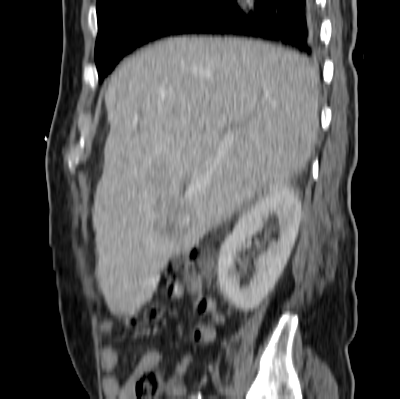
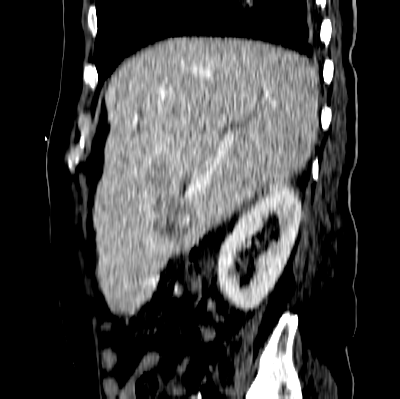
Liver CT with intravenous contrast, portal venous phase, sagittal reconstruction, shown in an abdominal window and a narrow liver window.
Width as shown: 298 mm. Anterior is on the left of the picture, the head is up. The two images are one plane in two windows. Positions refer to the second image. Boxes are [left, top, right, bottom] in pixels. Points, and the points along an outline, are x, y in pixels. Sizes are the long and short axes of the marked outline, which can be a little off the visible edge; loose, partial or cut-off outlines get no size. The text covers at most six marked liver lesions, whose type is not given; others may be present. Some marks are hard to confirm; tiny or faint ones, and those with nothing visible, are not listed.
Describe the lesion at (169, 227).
Lobulated hypoattenuating mass lesion in the liver. It is hypoattenuating to the liver parenchyma by about 25 HU (75 versus 100 HU). It may consist of adjoining lesions.
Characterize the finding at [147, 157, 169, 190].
Oval faintly hypoattenuating focal lesion in the liver, about 26 x 17 mm. It measures about 90 HU against about 105 HU in the liver around it.